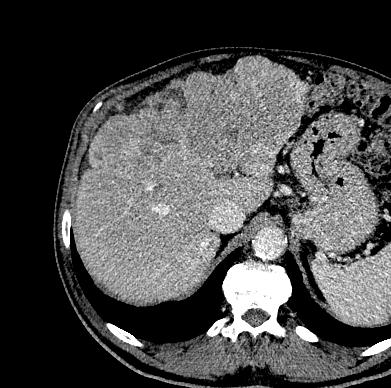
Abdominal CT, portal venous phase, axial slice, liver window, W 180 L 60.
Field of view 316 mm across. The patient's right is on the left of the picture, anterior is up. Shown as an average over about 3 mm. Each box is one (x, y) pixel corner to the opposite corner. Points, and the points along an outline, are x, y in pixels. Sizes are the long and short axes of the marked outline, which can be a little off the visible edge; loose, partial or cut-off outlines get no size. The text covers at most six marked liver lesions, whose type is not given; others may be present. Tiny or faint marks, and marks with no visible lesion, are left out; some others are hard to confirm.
{"findings": "Large almost isoattenuating mass lesion mostly in the left hepatic lobe.", "appearance": "Its attenuation is about 65 HU; the adjacent liver is about 70 HU.", "position": "(227, 119).", "impression": "Large almost isoattenuating mass lesion mostly in the left hepatic lobe."}